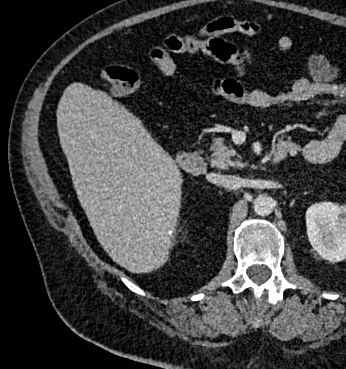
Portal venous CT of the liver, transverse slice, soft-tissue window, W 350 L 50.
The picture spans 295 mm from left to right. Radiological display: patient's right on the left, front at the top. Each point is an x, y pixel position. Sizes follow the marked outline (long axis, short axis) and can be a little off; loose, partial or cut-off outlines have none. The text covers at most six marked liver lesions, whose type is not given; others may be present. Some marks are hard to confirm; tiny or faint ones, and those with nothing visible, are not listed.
No liver lesion is outlined on this slice. The liver measures about 85 HU.